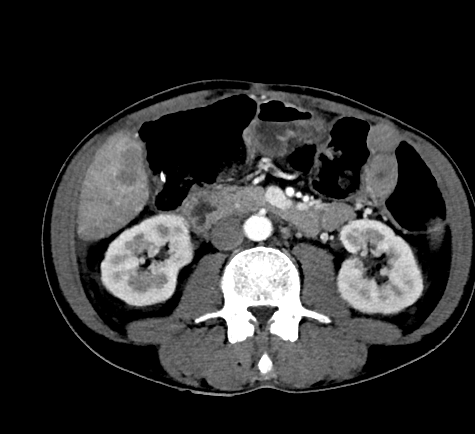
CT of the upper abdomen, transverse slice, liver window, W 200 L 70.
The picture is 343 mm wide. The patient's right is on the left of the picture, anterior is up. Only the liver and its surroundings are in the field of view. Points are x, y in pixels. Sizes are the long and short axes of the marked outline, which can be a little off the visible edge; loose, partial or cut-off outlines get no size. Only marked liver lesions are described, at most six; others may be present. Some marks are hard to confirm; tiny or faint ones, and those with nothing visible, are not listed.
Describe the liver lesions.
A round hypoattenuating lesion is seen in the right lobe; it measures about 16 x 14 mm on this slice.
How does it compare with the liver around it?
It is hypoattenuating to the liver parenchyma by about 20 HU (60 versus 80 HU).